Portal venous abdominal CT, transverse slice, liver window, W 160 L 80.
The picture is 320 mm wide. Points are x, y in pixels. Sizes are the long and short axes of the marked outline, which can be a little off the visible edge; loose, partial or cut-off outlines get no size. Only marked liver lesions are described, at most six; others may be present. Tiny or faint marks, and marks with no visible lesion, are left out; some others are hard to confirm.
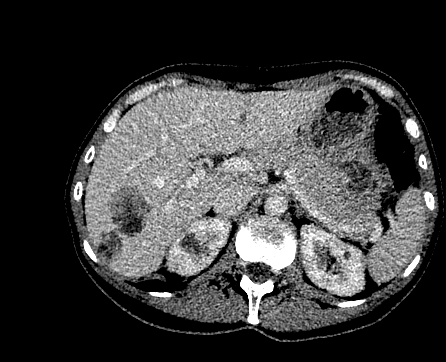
Description: Lobulated hypoattenuating, poorly enhancing mass in the right hepatic lobe, about 56 x 31 mm overall. It is hypoattenuating to the liver parenchyma by about 45 HU (55 versus 100 HU). Its outline is notched, as when neighboring lesions touch.
Summary: Lobulated hypoattenuating, poorly enhancing mass in the right hepatic lobe, 5.6 cm on this slice.